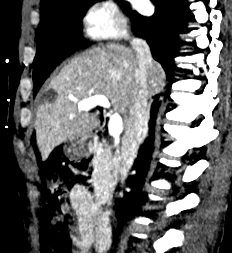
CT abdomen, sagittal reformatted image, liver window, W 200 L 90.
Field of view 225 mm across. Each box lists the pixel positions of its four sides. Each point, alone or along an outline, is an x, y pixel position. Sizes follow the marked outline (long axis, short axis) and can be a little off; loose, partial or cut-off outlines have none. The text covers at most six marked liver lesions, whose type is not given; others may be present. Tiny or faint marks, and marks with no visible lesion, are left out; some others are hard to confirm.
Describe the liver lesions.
This plane shows a hypoattenuating lesion in the left hepatic lobe, about 19 by 15 mm.
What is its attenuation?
It measures about 55 HU against about 125 HU in the liver around it.
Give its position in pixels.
Its outline runs through (43, 89) (53, 89) (56, 92) (55, 99) (50, 102) (41, 103) (38, 99) (38, 96) (39, 93).